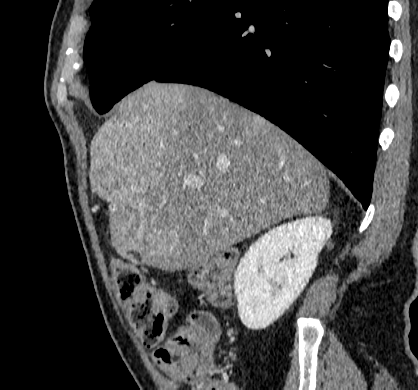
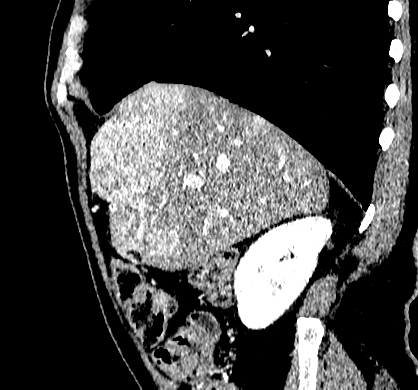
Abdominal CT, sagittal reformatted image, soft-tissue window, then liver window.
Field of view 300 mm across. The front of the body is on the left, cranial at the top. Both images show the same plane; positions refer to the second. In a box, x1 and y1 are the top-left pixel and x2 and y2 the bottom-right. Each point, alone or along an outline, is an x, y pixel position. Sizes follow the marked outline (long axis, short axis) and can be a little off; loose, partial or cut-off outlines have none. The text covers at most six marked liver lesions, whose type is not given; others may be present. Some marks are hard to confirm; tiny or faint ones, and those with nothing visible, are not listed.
Findings: Three marked liver lesions are seen on this plane. (1) Lesion, in the liver, subcapsular, at (103, 180). (2) Hyperattenuating lesion in the right lobe, at (169, 238). (3) Hyperattenuating lesion in the right hepatic lobe, subcapsular, at (258, 123). This plane passes near its edge.
IMPRESSION: Three liver lesions on this plane.